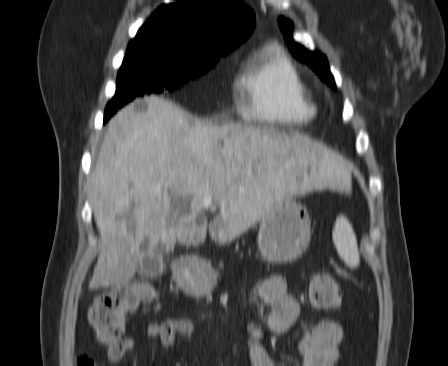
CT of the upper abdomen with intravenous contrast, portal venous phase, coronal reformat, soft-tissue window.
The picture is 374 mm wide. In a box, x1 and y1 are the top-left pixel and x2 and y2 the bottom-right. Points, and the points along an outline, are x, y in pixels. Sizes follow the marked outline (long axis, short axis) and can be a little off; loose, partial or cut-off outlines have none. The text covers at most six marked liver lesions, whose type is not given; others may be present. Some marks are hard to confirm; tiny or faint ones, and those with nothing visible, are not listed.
This plane shows at least six marked areas, which belong to at least two liver lesions. (1a) Large hypoattenuating part, in the liver, at (178, 210). (1b) Lobulated poorly enhancing, hypoattenuating part, in the liver, at (129, 218). (1c) Hypoattenuating part, in the liver, at (148, 248). (1d) Hypoattenuating, poorly enhancing part, in the left liver lobe, subcapsular, at (218, 225). (2) Hypoattenuating focal lesion, 13 x 12 mm, in the liver, subcapsular, outline 139,99 142,99 142,101 146,102 147,105 146,110 144,110 143,113 135,113 135,111 133,110 133,105 135,104 135,102 138,102. (1e) 5 x 3 mm hypoattenuating part in the left liver lobe, within x1=220 y1=141 x2=223 y2=146. Part 1a is hypoattenuating to the liver parenchyma by about 30 HU (55 versus 85 HU). It enhances only in part, measuring from about 15 to 80 HU.